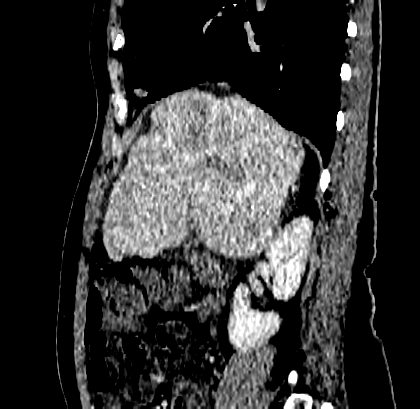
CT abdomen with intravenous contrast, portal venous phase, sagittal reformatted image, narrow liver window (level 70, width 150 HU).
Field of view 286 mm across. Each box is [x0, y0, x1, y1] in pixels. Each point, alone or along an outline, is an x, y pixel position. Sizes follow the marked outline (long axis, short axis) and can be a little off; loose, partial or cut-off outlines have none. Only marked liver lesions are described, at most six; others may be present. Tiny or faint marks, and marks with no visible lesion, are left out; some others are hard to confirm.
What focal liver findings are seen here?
This plane shows two marked liver lesions. (1) Lobulated heterogeneously enhancing lesion, in the liver, at (200, 130). (2) Hypoattenuating lesion, in the right hepatic lobe, at (252, 230).
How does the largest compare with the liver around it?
Lesion 1's values run from about 50 to 110 HU. It may consist of adjoining lesions.